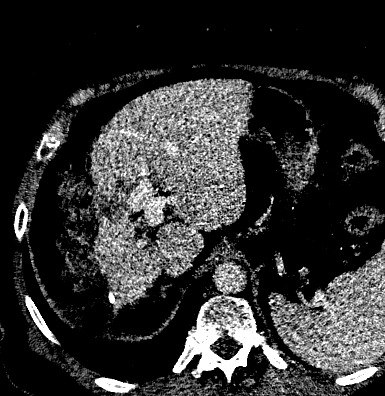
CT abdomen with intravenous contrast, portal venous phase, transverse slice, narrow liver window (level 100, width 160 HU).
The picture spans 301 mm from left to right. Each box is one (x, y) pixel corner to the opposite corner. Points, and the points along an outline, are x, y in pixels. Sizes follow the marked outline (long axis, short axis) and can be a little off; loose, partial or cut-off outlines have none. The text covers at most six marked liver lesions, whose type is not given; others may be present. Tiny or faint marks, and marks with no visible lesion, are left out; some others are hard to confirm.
Findings: There is a hypoattenuating mass lesion in the liver. Its attenuation is about 65 HU; the adjacent liver is about 110 HU. It is partially enhancing, ranging from about 30 to 110 HU. Location on the image: (114, 206).
Conclusion: Hypoattenuating mass lesion in the liver.